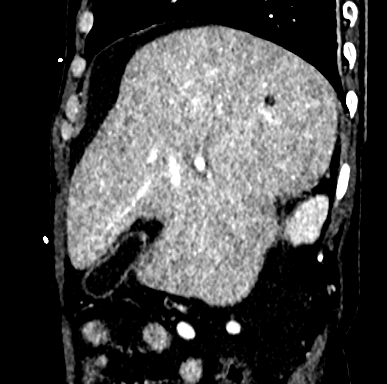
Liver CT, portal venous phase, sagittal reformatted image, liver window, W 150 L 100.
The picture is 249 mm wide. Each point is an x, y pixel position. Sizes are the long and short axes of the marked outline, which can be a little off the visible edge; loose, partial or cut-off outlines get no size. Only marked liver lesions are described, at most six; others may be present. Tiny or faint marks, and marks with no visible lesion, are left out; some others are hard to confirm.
FINDINGS: At least two marked liver lesions are seen on this plane. (1) Hypoattenuating lesion, 8 mm, in the right liver lobe, toward the back, at (269, 100). (2) Hypoattenuating focal lesion in the liver, at (127, 119). Only its margin lies in this plane. At this size, both are too small to characterize.
Impression: Multiple liver lesions, up to 8 mm here.